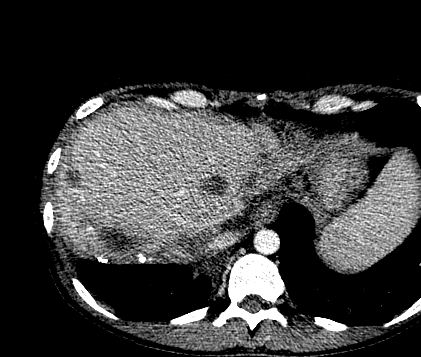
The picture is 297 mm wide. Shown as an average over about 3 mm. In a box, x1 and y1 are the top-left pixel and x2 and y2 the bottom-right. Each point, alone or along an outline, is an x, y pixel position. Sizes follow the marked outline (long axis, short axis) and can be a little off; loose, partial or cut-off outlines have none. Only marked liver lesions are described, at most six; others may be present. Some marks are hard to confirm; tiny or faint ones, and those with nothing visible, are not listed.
Abdominal CT, portal venous phase, transverse slice, liver window, W 150 L 80.
{"findings": "This slice shows at least three marked liver lesions. (1) Hypoattenuating, poorly enhancing mass lesion in the liver, at (127, 240). (2) 20 by 15 mm oval hypoattenuating, poorly enhancing focal lesion in the liver, within x1=200 y1=175 x2=227 y2=195. (3) Hypoattenuating, poorly enhancing focal lesion, 13 by 11 mm, in the liver, within x1=66 y1=170 x2=80 y2=186.", "appearance": "Lesion 1 measures about 45 HU against about 85 HU in the liver around it.", "impression": "Multiple liver lesions. All are hypoattenuating to the liver."}